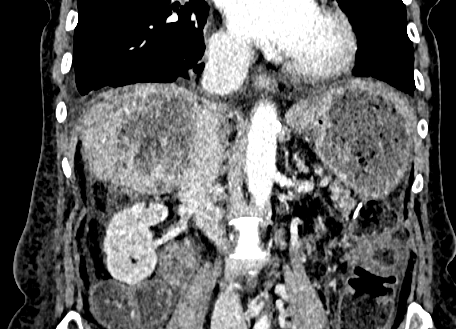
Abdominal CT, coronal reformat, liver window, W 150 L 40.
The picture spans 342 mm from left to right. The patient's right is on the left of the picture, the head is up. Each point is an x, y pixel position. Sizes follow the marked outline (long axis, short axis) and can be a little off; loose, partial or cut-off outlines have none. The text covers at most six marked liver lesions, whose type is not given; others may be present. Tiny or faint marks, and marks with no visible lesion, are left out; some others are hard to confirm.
Description: This plane shows a large hypoattenuating lesion mainly in the right lobe. Its attenuation is about 40 HU; the adjacent liver is about 65 HU. Location on the image: (159, 133).
Impression: Large hypoattenuating lesion mainly in the right lobe on this plane.